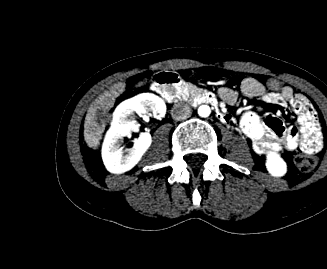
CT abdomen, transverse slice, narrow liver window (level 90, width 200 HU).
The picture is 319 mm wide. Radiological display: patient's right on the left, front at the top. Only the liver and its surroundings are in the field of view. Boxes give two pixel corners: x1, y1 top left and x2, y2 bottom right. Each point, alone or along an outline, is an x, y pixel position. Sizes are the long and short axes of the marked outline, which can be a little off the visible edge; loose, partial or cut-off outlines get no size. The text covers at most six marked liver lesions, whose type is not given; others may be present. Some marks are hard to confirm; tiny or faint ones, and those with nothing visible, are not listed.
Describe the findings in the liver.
A hypoattenuating focal lesion is seen in the right lobe; it measures about 1.5 x 1.2 cm on this slice.
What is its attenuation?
Its attenuation is about 50 HU; the adjacent liver is about 95 HU.
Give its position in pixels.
Location on the image: x1=96 y1=109 x2=107 y2=123.